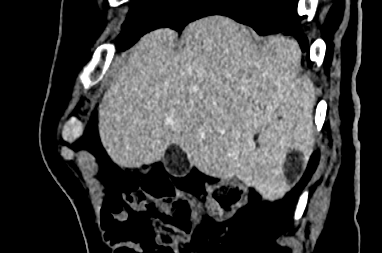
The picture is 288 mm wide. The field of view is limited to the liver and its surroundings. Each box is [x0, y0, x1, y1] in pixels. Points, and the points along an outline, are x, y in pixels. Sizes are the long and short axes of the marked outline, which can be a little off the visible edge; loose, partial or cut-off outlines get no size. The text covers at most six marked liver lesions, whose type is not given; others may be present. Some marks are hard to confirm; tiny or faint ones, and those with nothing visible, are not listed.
Liver CT with intravenous contrast, portal venous phase, sagittal reformat, liver window.
Findings: This plane shows an oval hypoattenuating lesion in the right liver lobe, toward the back, abutting the liver capsule, about 26 by 16 mm. It measures about 20 HU against about 105 HU in the liver around it. It is well circumscribed. Its edge follows 290,149 298,150 303,155 303,169 293,182 287,181 285,178 283,167 287,151.
Impression: Oval hypoattenuating lesion in the right liver lobe, 2.6 cm on this plane.